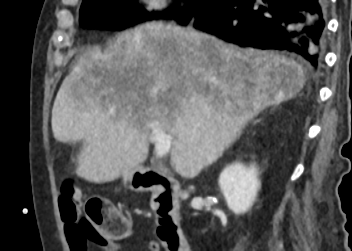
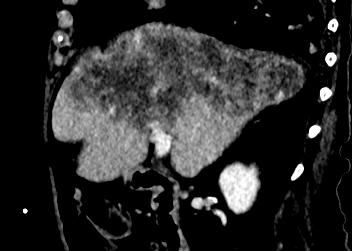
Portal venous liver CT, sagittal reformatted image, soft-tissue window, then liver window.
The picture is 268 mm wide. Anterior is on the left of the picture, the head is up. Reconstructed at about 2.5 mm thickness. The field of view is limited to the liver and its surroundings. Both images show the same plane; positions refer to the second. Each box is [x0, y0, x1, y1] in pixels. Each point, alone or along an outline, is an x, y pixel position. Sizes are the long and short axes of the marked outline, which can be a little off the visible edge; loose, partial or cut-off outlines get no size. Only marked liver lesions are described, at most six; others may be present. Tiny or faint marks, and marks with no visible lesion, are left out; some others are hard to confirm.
- Findings: Large lobulated hypoattenuating mass in the liver.
- Appearance: It measures about 65 HU against about 110 HU in the liver around it. It enhances only in part, measuring from about 35 to 95 HU. It could be a cluster of lesions or two adjacent lesions that have merged.
- Position: (141, 81).
- Impression: Large lobulated hypoattenuating mass in the liver.